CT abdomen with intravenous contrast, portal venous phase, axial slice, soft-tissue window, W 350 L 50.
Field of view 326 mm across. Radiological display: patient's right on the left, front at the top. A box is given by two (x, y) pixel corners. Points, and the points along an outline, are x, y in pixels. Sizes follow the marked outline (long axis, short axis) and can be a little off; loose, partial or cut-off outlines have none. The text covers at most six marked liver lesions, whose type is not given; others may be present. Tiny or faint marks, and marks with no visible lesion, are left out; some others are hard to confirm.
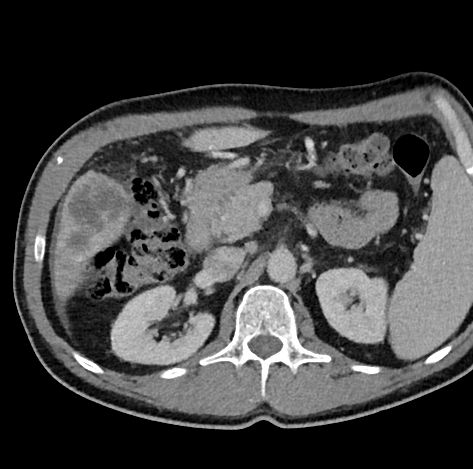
Findings: Hypoattenuating, poorly enhancing mass lesion in the right lobe. It is larger on the slices above. It is hypoattenuating to the liver parenchyma by about 40 HU (35 versus 75 HU). It may consist of adjoining lesions. It lies at (94, 207).
Summary: Hypoattenuating, poorly enhancing mass lesion in the right lobe.